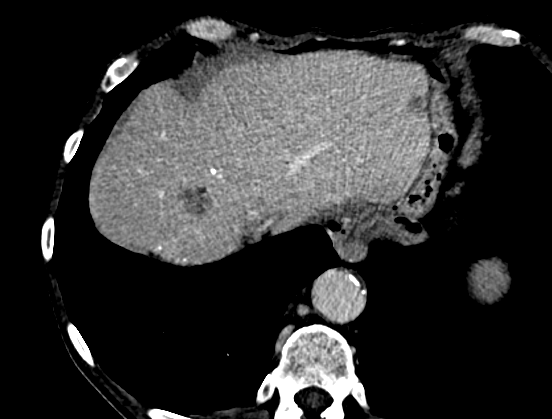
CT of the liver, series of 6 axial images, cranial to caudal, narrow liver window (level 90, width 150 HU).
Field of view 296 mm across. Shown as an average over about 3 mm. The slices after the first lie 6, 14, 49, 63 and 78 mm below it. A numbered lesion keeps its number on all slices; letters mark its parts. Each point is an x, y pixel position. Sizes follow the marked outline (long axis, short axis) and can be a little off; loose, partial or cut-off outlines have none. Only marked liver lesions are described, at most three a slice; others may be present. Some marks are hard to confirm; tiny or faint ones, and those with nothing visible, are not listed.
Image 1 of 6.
Two focal liver lesions are marked on this slice. (1) 1.7 x 1.6 cm hypoattenuating lesion in the liver, at (196, 200). (2) 0.8 cm hypoattenuating focal lesion in the left liver lobe, at (415, 104). Lesion 2 is too small to characterize. Lesion 1 measures about 70 HU against about 100 HU in the liver around it.
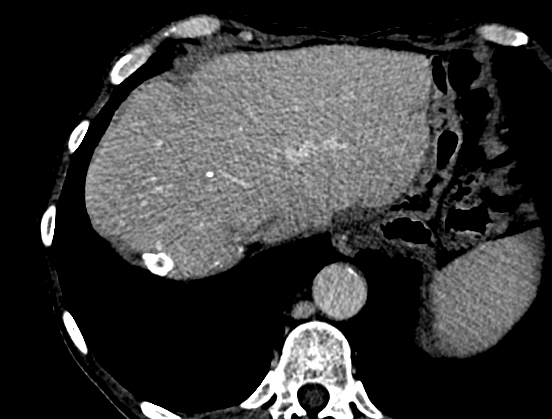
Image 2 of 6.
(3) This slice shows a hyperattenuating focal lesion in the right lobe. A markedly hyperattenuating focus of over 300 HU lies within it. Position: (157, 266).
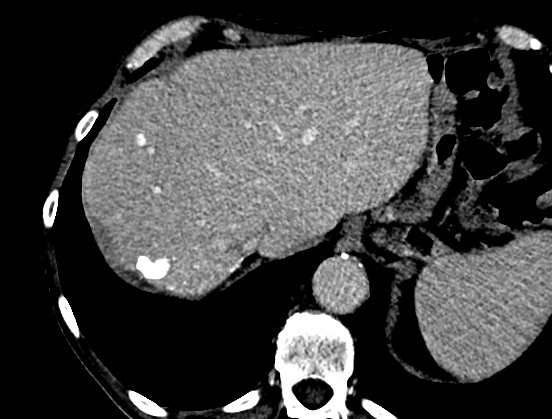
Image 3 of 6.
(3) Ovoid markedly hyperattenuating lesion in the right hepatic lobe, about 1.7 x 1.3 cm. It contains markedly hyperattenuating material (over 500 HU).
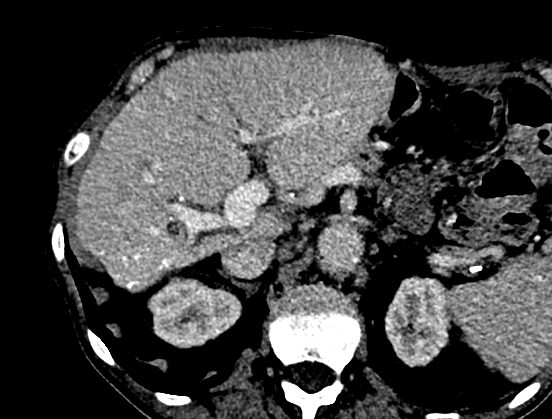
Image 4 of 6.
(4) Hypoattenuating lesion in the right liver lobe, about 0.8 cm. It is too small to characterize. Location on the image: (173, 229).
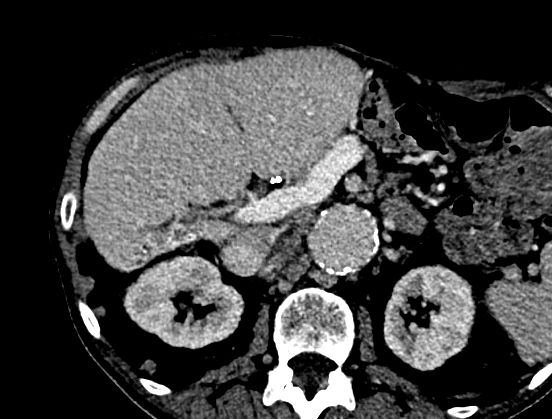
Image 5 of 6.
No focal liver lesion is marked on this slice.
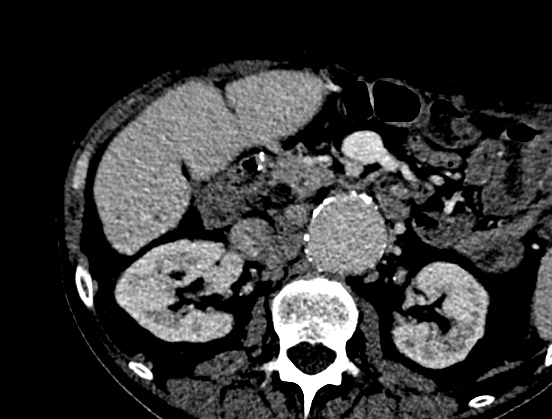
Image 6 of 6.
No focal liver lesion is marked on this slice.
IMPRESSION: These slices show four marked liver lesions in both lobes.